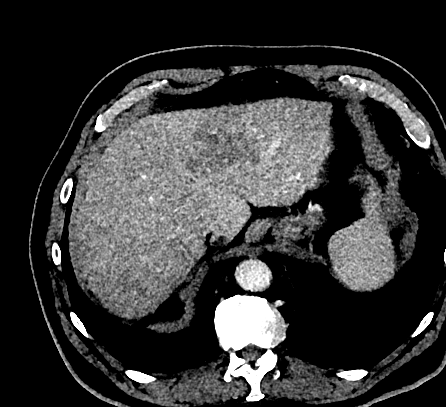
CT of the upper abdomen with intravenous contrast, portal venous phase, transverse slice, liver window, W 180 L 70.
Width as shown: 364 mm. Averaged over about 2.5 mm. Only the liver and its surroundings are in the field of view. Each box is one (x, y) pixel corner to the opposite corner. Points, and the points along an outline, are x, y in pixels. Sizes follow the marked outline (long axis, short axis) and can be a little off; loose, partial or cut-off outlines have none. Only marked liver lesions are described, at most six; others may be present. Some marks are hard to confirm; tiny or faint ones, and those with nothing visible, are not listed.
Hypoattenuating lesion mainly in the left lobe, about 60 x 50 mm. Its attenuation is about 65 HU; the adjacent liver is about 90 HU. Outline: 221,110 228,110 234,114 236,123 234,129 253,140 259,160 256,164 248,165 242,169 230,166 214,174 194,173 186,165 194,153 196,145 192,134 212,113.